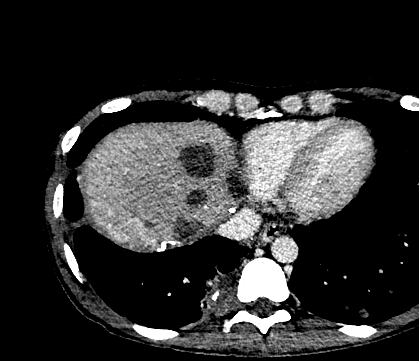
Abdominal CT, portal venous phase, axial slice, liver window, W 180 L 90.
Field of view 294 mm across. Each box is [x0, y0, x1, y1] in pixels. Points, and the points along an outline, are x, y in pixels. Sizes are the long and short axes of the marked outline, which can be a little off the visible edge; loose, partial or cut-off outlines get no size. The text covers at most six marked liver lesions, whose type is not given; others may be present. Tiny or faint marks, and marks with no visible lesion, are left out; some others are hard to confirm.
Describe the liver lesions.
This slice shows five marked areas, which belong to three liver lesions. (1a) Rounded hypoattenuating part, in the liver, at (199, 160). It is larger on the slices below. (2) 2.3 x 1.7 cm poorly enhancing, hypoattenuating lesion in the right hepatic lobe, posteriorly, abutting the liver capsule, within [174, 218, 205, 242]. (1b) Ovoid hypoattenuating part, in the liver, at (237, 187). This slice passes near its upper end. (3) Hypoattenuating lesion, 1.5 x 1.2 cm, in the liver, within [187, 189, 207, 206]. (1c) Poorly enhancing, hypoattenuating part in the right hepatic lobe, toward the back, at (150, 225). This slice passes near its upper end.
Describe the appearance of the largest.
Part 1a's attenuation is about 30 HU; the adjacent liver is about 95 HU. It is well circumscribed.